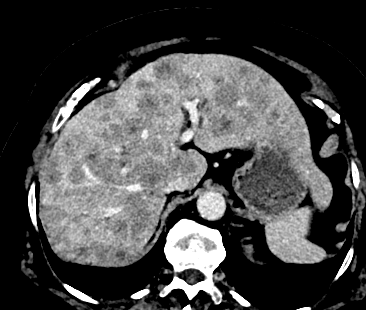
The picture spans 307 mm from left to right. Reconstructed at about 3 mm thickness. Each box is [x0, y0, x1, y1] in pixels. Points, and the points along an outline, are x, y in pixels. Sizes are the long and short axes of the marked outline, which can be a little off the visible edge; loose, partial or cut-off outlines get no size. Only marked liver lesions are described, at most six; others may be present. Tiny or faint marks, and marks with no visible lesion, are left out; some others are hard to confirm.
Portal venous liver CT, transverse slice, narrow liver window (level 70, width 180 HU).
This slice shows at least eight marked areas, which belong to at least six liver lesions. (1a) Large faintly hypoattenuating part in the liver, at (153, 108). (1b) Large faintly hypoattenuating part, in the left hepatic lobe, subcapsular, at (242, 94). (1c) Hypoattenuating part in the right lobe, posteriorly, abutting the liver capsule, at (109, 256). (2) Lobulated hypoattenuating mass in the left lobe, at (167, 68). (3) Round hypoattenuating focal lesion, 16 x 14 mm, in the right hepatic lobe, outline 50,166 55,167 60,173 60,179 55,184 51,184 47,182 45,179 46,171. (4) Mildly hypoattenuating focal lesion, 15 x 12 mm, in the right lobe, toward the back, outline 58,230 62,230 66,238 61,245 55,246 51,242 51,236. Part 1a measures about 80 HU against about 95 HU in the liver around it. Its outline is notched, as when neighboring lesions touch.